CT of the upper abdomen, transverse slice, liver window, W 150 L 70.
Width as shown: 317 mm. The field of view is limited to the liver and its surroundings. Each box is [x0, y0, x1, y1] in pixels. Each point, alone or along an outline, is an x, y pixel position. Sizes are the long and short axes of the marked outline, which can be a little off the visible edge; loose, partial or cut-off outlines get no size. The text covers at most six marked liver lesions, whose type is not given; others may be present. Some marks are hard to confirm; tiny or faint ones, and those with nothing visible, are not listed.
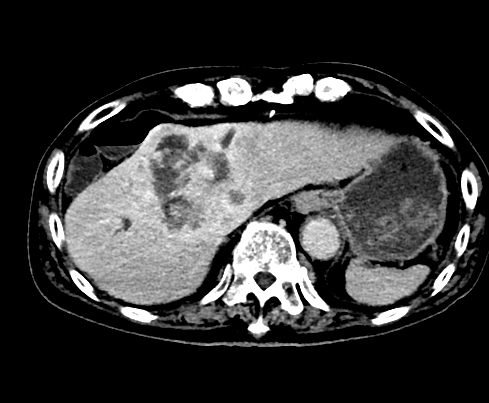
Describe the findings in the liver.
Large hypoattenuating mass lesion mostly in the right hepatic lobe.
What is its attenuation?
Its attenuation is about 75 HU; the adjacent liver is about 110 HU. It is heterogeneous, ranging from about 35 to 110 HU. It could be a cluster of lesions or two adjacent lesions that have merged.
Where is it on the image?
Location on the image: (186, 176).